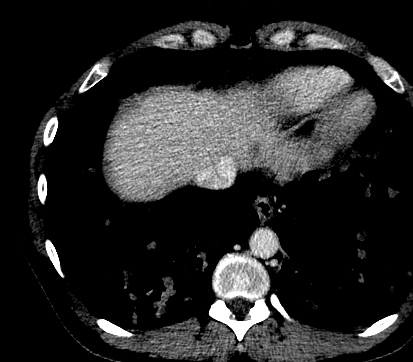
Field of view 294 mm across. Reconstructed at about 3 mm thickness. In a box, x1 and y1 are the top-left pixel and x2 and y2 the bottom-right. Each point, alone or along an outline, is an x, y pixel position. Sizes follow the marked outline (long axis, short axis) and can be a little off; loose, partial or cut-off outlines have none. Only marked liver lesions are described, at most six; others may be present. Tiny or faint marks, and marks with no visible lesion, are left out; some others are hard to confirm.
Abdominal CT, transverse slice, liver window.
A hypoattenuating lesion is seen in the left lobe; it measures about 1.0 x 0.9 cm on this slice. Its attenuation is about 70 HU; the adjacent liver is about 95 HU. Position: x1=249 y1=143 x2=260 y2=157.